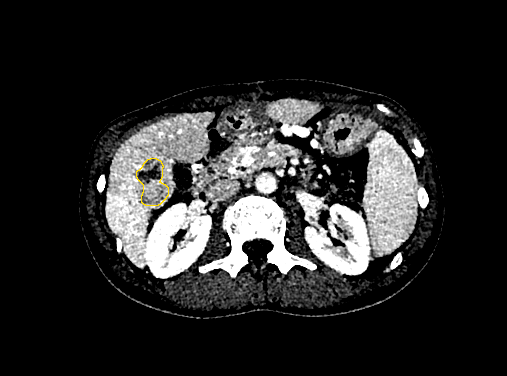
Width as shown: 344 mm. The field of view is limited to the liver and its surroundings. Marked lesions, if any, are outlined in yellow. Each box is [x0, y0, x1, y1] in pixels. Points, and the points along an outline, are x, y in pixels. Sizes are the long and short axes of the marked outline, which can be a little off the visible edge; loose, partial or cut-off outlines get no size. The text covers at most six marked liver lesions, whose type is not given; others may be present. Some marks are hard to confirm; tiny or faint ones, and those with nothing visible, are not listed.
CT abdomen, axial image, narrow liver window (level 120, width 160 HU).
FINDINGS: Lobulated hypoattenuating lesion in the right lobe, about 32 x 17 mm overall. It is hypoattenuating to the liver parenchyma by about 35 HU (120 versus 155 HU). It is heterogeneous, ranging from about 45 to 160 HU. It may consist of adjoining lesions.
Impression: Lobulated hypoattenuating lesion in the right lobe, up to 3.2 cm here.